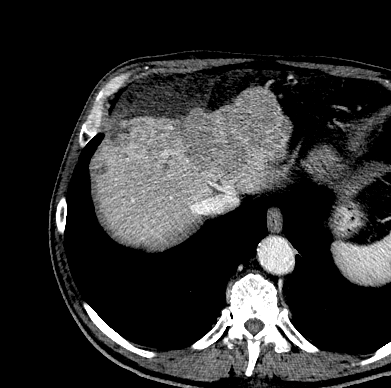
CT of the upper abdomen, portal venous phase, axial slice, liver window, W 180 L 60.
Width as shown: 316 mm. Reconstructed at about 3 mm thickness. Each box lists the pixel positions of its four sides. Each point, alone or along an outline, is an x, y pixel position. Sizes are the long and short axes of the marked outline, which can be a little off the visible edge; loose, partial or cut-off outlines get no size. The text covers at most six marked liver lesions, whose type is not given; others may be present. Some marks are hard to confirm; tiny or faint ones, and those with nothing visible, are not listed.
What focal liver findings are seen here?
This slice shows at least four marked liver lesions. (1) Large slightly hypoattenuating mass lesion mostly in the left hepatic lobe, at (223, 145). (2) Hypoattenuating lesion, in the right lobe, at (123, 132). (3) Hypoattenuating focal lesion, in the right lobe, at (102, 169). (4) 4 mm hypoattenuating lesion in the liver, within left=164, top=164, right=167, bottom=168. At this size, lesion 4 is too small to characterize.
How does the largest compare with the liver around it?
Lesion 1 is hypoattenuating to the liver parenchyma by about 10 HU (65 versus 75 HU).